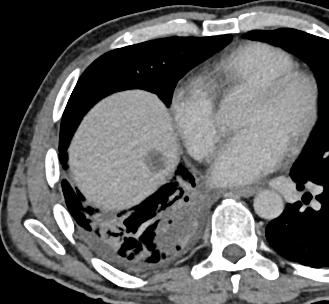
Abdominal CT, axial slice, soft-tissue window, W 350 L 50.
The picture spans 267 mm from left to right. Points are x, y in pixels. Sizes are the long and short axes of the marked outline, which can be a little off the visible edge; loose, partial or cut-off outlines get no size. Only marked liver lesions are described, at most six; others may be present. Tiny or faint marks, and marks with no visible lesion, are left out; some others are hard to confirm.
On this image: This slice shows a round hypoattenuating focal lesion in the right lobe, about 2.0 x 1.8 cm. Its attenuation is about 35 HU; the adjacent liver is about 90 HU.
Impression: Round hypoattenuating focal lesion, 2.0 cm, in the right lobe.